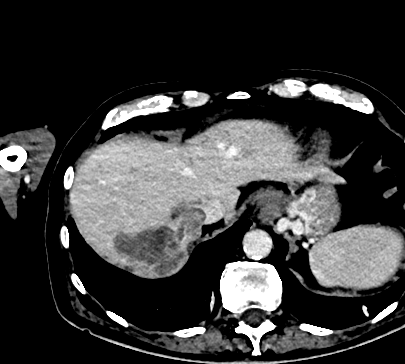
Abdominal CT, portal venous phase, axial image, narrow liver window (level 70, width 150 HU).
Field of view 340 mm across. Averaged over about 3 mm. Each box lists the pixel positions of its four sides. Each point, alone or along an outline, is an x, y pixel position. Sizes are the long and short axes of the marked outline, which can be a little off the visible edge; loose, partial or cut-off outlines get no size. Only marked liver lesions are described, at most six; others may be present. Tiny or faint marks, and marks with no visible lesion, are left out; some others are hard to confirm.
- Findings: There is a hypoattenuating, poorly enhancing lesion mainly in the right lobe, measuring about 81 x 41 mm overall.
- Appearance: Its attenuation is about 55 HU; the adjacent liver is about 95 HU. It may consist of adjoining lesions.
- Position: Its outline runs through (182, 202) (199, 202) (205, 217) (195, 234) (186, 233) (179, 240) (185, 256) (175, 269) (165, 274) (145, 273) (140, 271) (133, 261) (116, 250) (115, 238) (120, 233) (135, 235) (144, 230) (160, 226) (167, 226) (177, 231) (179, 223) (173, 220) (170, 215) (172, 208).
- Impression: Hypoattenuating, poorly enhancing lesion, 8.1 cm, mainly in the right lobe.